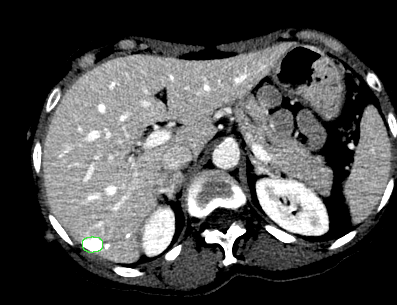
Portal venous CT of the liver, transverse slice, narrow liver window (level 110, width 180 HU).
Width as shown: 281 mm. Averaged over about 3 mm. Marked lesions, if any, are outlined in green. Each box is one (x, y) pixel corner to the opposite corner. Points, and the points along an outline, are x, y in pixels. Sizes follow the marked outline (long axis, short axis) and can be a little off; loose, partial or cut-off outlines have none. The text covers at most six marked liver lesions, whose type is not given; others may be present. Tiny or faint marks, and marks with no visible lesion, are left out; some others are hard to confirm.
Description: Markedly hyperattenuating lesion in the right liver lobe, toward the back, about 14 x 10 mm. It contains markedly hyperattenuating material (over 1000 HU) at (95, 244).
Summary: Markedly hyperattenuating lesion in the right liver lobe, 1.4 cm on this slice.